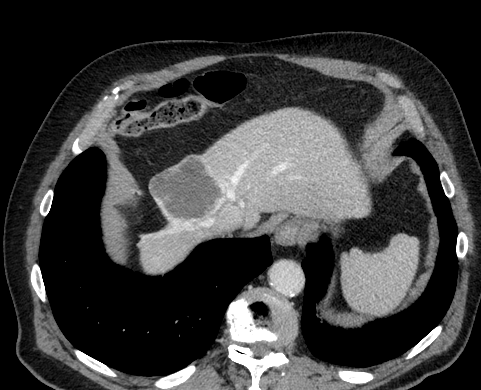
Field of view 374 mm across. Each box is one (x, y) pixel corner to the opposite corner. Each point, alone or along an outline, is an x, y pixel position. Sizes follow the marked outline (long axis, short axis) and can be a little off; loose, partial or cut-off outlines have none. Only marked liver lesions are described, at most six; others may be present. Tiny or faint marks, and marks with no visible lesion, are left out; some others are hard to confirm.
CT of the liver, portal venous phase, axial slice, soft-tissue window, W 400 L 50.
FINDINGS: There is a hypoattenuating, poorly enhancing mass lesion in the liver, subcapsular, measuring about 54 by 47 mm. It is hypoattenuating to the liver parenchyma by about 95 HU (40 versus 135 HU). Its outline runs through 188,159 195,159 203,165 206,173 218,187 219,196 211,208 202,217 179,218 171,215 166,210 162,202 154,195 151,189 151,182 156,176 179,166.
Conclusion: Hypoattenuating, poorly enhancing mass lesion, 5.4 cm, in the liver.